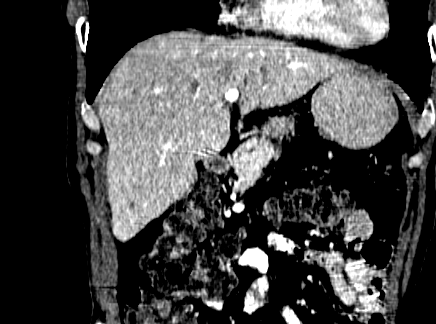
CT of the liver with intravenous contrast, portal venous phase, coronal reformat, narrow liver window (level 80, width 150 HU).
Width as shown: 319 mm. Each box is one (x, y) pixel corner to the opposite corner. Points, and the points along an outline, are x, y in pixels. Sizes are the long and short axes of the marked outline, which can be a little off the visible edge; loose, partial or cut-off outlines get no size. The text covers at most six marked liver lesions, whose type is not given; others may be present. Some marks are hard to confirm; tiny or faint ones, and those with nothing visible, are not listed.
Findings: This plane shows at least two marked liver lesions. (1) Hypoattenuating lesion in the left liver lobe, at (227, 70). (2) 0.6 cm hypoattenuating lesion in the liver, outline 192,82 197,82 197,86 195,89 192,89 191,87. At this size, lesion 2 is too small to characterize. Lesion 1 measures about 80 HU against about 105 HU in the liver around it.
Summary: Multiple liver lesions.